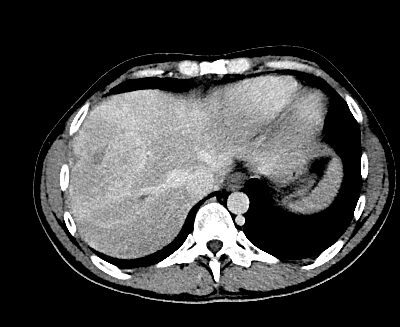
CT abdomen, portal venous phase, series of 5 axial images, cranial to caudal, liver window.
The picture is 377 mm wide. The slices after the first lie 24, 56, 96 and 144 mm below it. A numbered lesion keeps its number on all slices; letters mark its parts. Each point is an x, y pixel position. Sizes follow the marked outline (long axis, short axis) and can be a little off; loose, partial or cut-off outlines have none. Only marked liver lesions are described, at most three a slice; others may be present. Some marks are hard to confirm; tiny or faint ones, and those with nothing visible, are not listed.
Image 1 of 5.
(1) An almost isoattenuating mass is seen in the right hepatic lobe. It measures about 85 HU against about 90 HU in the liver around it. Position: (103, 154).
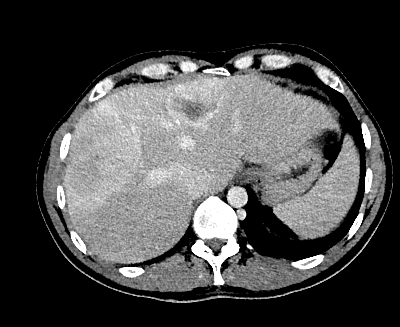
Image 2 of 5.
(2) This slice shows a hypoattenuating lesion mostly in the left hepatic lobe. Its attenuation is about 70 HU; the adjacent liver is about 100 HU. Location on the image: (193, 108).
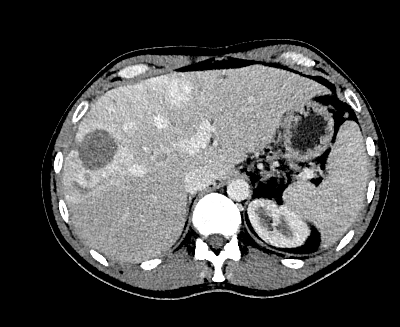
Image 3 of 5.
This slice shows at least three marked liver lesions. (1) 4.0 x 3.5 cm poorly enhancing, hypoattenuating lesion in the right lobe, at (97, 149). (3) Hypoattenuating lesion, 1.4 x 0.7 cm, in the right lobe, at (83, 189). (4) 0.4 cm hypoattenuating focal lesion in the left liver lobe, at (224, 76). Lesion 4 is too small to characterize. Lesion 1's attenuation is about 55 HU; the adjacent liver is about 95 HU.
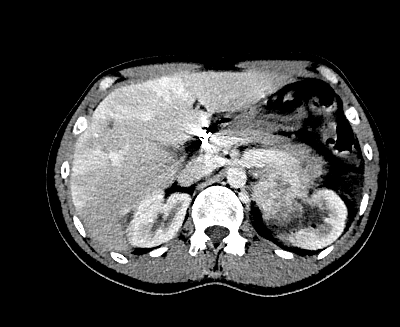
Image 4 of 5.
(5) This slice shows a hypoattenuating lesion in the right lobe, about 0.8 x 0.6 cm. It is too small to characterize. It lies at (110, 123).
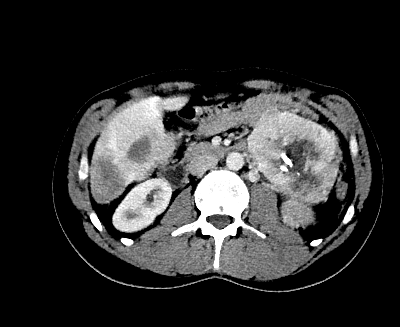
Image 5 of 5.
This slice shows two marked liver lesions. (6) Hypoattenuating, poorly enhancing mass, in the right hepatic lobe, at (108, 178). (7) Hypoattenuating, poorly enhancing lesion in the right hepatic lobe, at (139, 152). Lesion 6 is hypoattenuating to the liver parenchyma by about 35 HU (60 versus 95 HU).
Impression: These slices show seven marked liver lesions in both lobes.